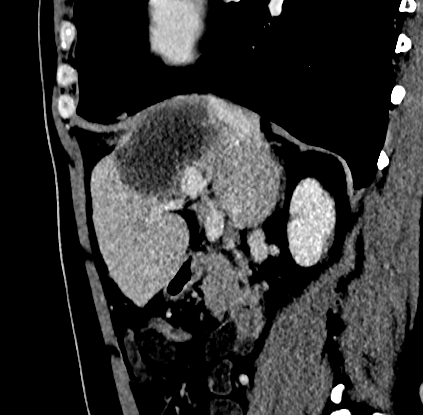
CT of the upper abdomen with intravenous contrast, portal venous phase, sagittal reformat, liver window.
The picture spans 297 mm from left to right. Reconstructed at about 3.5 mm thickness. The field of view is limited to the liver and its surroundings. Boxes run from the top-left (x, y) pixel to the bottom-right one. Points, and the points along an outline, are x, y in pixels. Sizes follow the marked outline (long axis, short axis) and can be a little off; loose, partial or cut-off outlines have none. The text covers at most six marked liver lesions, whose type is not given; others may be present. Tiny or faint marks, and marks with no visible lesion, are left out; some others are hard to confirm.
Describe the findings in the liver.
Poorly enhancing, hypoattenuating mass in the liver, about 8.0 x 4.9 cm.
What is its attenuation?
It is hypoattenuating to the liver parenchyma by about 50 HU (40 versus 90 HU).
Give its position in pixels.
Outline: 169,100 204,101 209,122 217,132 199,159 183,168 179,174 173,192 169,196 160,199 154,194 137,192 124,182 119,170 116,153 119,148 128,142 140,118 147,111 168,104.